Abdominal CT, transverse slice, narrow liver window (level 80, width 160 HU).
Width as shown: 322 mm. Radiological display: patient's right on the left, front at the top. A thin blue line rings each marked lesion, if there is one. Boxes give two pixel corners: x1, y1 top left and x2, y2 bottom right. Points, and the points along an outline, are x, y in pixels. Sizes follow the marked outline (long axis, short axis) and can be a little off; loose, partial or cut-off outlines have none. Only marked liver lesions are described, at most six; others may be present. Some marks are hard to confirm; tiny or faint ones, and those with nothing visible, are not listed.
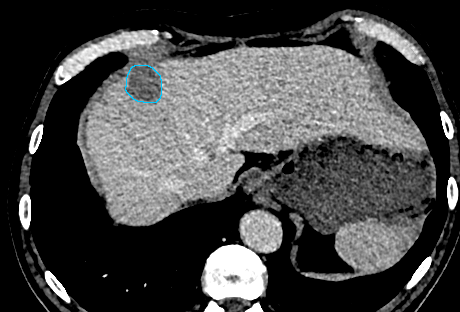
{"findings": "A rounded hypoattenuating lesion is seen in the liver; it measures about 29 x 24 mm on this slice.", "appearance": "Its attenuation is about 60 HU; the adjacent liver is about 95 HU.", "impression": "Rounded hypoattenuating lesion, 2.9 cm, in the liver."}